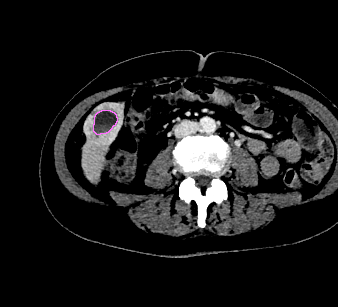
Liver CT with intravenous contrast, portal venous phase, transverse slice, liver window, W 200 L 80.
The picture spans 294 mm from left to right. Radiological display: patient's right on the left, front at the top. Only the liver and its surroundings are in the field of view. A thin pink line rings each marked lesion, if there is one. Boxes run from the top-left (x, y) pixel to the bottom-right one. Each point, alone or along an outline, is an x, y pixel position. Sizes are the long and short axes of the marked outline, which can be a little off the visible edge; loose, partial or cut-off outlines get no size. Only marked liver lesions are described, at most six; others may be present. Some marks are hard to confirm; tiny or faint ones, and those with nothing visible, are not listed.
FINDINGS: There is an ovoid hypoattenuating lesion in the right lobe, measuring about 23 x 17 mm. Its attenuation is about 20 HU; the adjacent liver is about 115 HU. It is well defined.
Impression: Ovoid hypoattenuating lesion, 2.3 cm, in the right lobe.